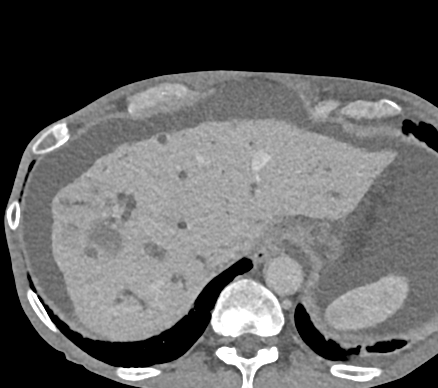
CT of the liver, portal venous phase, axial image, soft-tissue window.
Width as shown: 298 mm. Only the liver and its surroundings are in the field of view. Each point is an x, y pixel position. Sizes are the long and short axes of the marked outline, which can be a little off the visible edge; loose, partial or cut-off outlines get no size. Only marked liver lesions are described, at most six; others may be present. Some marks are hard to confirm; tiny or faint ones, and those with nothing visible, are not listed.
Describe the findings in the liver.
This slice shows at least five marked areas, which belong to at least two liver lesions. (1a) Round hypoattenuating, poorly enhancing part, in the right liver lobe, at (103, 235). This slice passes near its upper end. (2) Ovoid hypoattenuating focal lesion, in the right lobe, at (151, 249). This slice passes near its lower end. (1b) Hypoattenuating part in the right liver lobe, at (70, 231). This slice passes near its upper end. (1c) Hypoattenuating part in the right liver lobe, at (64, 202). It is larger on the slices below. (1d) Hypoattenuating part in the right liver lobe, at (108, 204). It is larger on the slices below.
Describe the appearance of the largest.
Part 1a measures about 50 HU against about 95 HU in the liver around it.